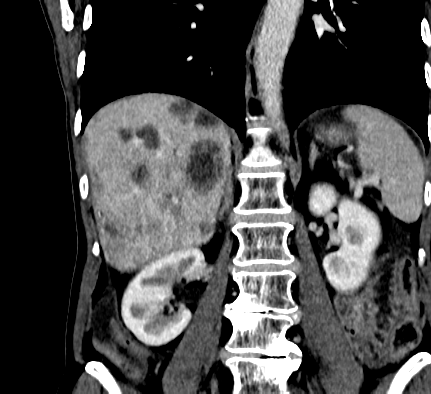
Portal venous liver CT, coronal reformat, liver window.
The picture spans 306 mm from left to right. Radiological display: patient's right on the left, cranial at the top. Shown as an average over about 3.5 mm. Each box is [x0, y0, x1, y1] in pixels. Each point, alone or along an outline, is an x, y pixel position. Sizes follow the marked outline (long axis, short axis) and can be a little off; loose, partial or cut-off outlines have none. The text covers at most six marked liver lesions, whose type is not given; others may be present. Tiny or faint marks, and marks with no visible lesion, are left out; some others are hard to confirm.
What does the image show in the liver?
This plane shows six marked areas, which belong to four liver lesions. (1a) Oval hypoattenuating, poorly enhancing part, 39 by 29 mm, in the liver, outline 206,138 217,142 221,148 224,165 221,177 214,187 206,192 199,192 189,187 187,184 184,177 184,164 186,155 191,145 194,142 205,140. (1b) 36 by 14 mm poorly enhancing, hypoattenuating part mainly in the right lobe, outline 177,100 188,100 189,102 210,111 217,117 218,122 212,127 201,127 196,125 192,120 181,119 180,117 174,115 170,109 171,104. (2) Lobulated hypoattenuating, poorly enhancing mass lesion, in the right lobe, at (148, 135). This plane passes near its edge. (1c) 16 by 15 mm hypoattenuating, poorly enhancing part in the right liver lobe, outline 139,164 147,165 150,171 149,180 144,185 136,184 131,178 132,169 134,166. (3) Poorly enhancing, hypoattenuating focal lesion, 12 by 9 mm, in the right lobe, outline 106,224 113,224 118,230 118,235 113,237 107,235 104,230 104,226. (4) 9 mm hypoattenuating lesion in the liver, within [200, 223, 211, 233].
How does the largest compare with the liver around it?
Part 1a is hypoattenuating to the liver parenchyma by about 45 HU (45 versus 90 HU).